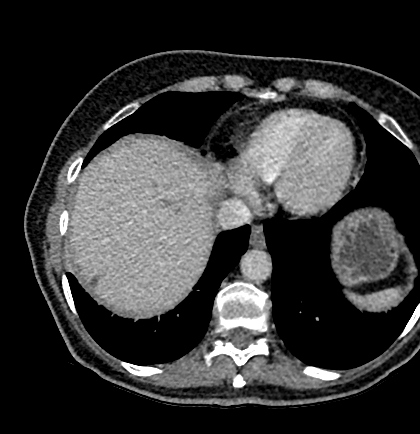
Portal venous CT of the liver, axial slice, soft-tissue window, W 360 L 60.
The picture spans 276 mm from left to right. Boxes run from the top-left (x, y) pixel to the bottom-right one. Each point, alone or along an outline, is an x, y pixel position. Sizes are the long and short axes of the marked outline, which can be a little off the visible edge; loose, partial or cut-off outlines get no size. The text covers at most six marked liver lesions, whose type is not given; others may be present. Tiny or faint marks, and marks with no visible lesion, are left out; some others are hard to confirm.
{"findings": "Hypoattenuating focal lesion in the right lobe, toward the back, about 7 by 5 mm. At this size it is too small to characterize.", "position": "(89, 277) to (97, 286).", "impression": "Hypoattenuating focal lesion in the right lobe, up to 7 mm here."}